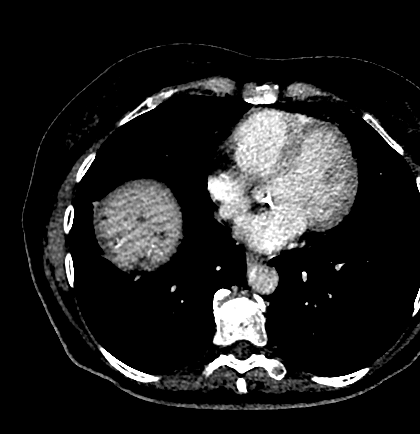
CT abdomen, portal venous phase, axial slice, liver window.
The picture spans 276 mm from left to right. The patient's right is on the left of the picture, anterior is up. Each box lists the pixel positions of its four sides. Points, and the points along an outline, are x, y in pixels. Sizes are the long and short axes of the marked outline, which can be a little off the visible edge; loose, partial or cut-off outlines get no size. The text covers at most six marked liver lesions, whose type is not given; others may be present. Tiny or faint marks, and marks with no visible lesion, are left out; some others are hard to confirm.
{"findings": "Three marked liver lesions are seen on this slice. (1) Hypoattenuating lesion, in the right liver lobe, at (143, 261). It is larger on the slices below. (2) 5 mm hypoattenuating focal lesion in the right liver lobe, within left=137, top=216, right=144, bottom=222. (3) Hypoattenuating focal lesion, 4 mm, in the right lobe, within left=160, top=233, right=164, bottom=238. Lesions 2 and 3 are too small to characterize.", "impression": "Multiple liver lesions in the right lobe. All are hypoattenuating to the liver."}